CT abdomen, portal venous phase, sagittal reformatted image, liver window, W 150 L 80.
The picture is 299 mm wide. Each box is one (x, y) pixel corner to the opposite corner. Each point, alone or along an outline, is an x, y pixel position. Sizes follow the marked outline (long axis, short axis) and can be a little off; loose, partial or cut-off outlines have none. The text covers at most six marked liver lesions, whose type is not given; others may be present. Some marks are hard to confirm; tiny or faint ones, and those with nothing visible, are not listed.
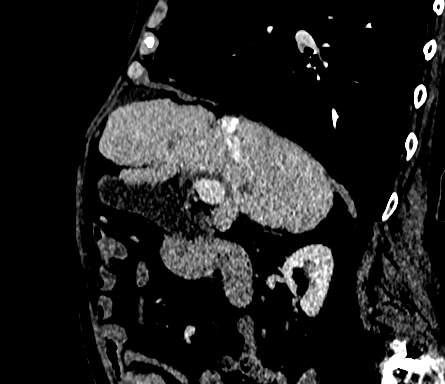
On this image: There is a hypoattenuating focal lesion in the liver, measuring about 8 x 6 mm. It is too small to characterize. Location on the image: (239, 185) to (250, 192).
Impression: Hypoattenuating focal lesion in the liver, 8 mm on this plane.